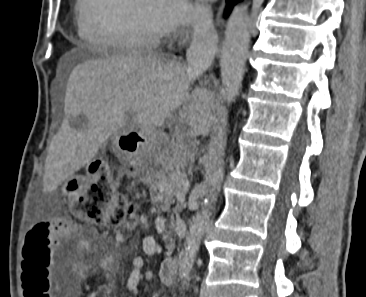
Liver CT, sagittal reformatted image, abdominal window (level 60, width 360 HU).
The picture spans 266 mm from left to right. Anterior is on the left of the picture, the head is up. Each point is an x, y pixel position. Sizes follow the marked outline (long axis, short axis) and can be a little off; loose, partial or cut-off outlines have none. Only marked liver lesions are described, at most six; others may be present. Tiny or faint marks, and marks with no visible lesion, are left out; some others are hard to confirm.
Findings: Two focal liver lesions are marked on this plane. (1) Hypoattenuating lesion, 1.6 x 1.4 cm, in the left lobe, at (78, 121). (2) 1.2 x 1.0 cm hypoattenuating focal lesion in the left lobe, at (129, 115). Lesion 1 measures about 30 HU against about 80 HU in the liver around it.
IMPRESSION: Two liver lesions in the left lobe, the largest 1.6 cm on this plane.